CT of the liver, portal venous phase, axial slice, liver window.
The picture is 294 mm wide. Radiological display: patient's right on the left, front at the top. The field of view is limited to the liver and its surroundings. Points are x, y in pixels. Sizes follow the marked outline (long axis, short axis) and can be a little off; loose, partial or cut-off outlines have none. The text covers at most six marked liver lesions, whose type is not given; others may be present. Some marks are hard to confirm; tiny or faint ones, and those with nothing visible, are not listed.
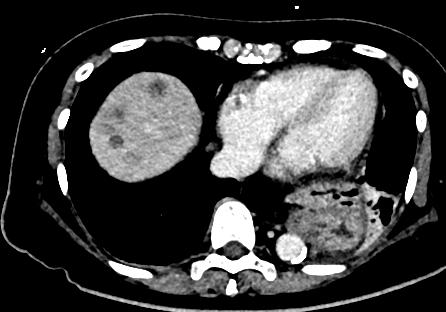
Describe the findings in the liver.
This slice shows three marked areas, which belong to two liver lesions. (1) Rounded hypoattenuating, poorly enhancing focal lesion, 13 by 12 mm, in the liver, at (158, 87). (2a) Poorly enhancing, hypoattenuating part in the right liver lobe, at (116, 140). (2b) Hypoattenuating part, 9 mm, in the right lobe, at (118, 113).
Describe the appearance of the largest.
Lesion 1 is hypoattenuating to the liver parenchyma by about 50 HU (45 versus 95 HU).